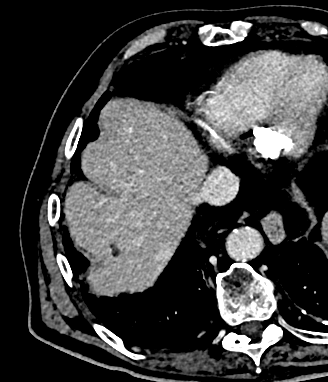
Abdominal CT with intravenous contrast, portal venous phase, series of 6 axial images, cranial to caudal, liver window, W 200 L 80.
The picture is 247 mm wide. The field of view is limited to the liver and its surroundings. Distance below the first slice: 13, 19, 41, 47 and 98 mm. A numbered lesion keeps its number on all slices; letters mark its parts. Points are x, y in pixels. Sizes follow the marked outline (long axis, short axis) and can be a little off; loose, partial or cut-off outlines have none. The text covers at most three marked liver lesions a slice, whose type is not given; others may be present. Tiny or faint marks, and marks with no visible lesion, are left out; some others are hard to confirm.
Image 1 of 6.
(1) A hypoattenuating lesion is seen in the right liver lobe. Position: (115, 252).
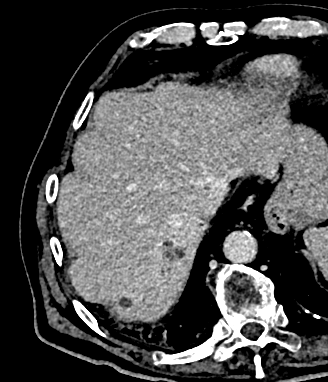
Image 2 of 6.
This slice shows two marked liver lesions. (2) Ovoid poorly enhancing, hypoattenuating focal lesion, in the right hepatic lobe, at (172, 253). This slice passes near its upper end. (3) Hypoattenuating lesion, 1.0 x 0.8 cm, in the right lobe, toward the back, at (124, 302). Lesion 2 is hypoattenuating to the liver parenchyma by about 50 HU (60 versus 110 HU).
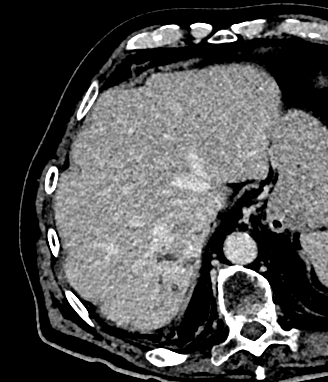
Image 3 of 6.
This slice shows three marked areas, which belong to two liver lesions. (2a) Hypoattenuating part in the right hepatic lobe, at (173, 253). It is larger on the slices below. (2b) Hypoattenuating part, in the liver, at (180, 225). This slice passes near its upper end. (4) Hypoattenuating focal lesion, 0.6 cm, in the right lobe, posteriorly, at (175, 289). At this size, lesion 4 is too small to characterize. Part 2a is hypoattenuating to the liver parenchyma by about 30 HU (85 versus 115 HU).
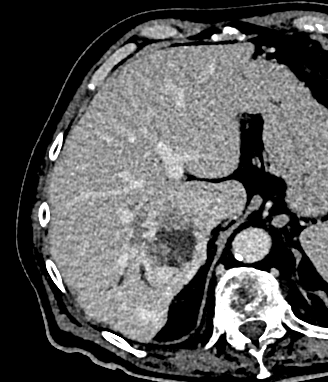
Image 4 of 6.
Two marked liver lesions are seen on this slice. (2) Hypoattenuating lesion, mainly in the right lobe, at (174, 245). (5) Hypoattenuating lesion in the right liver lobe, at (140, 219). Lesion 2's attenuation is about 60 HU; the adjacent liver is about 110 HU. It is partially enhancing, ranging from about 20 to 100 HU.
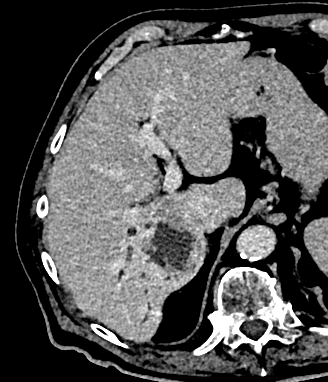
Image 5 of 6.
(2) There is a lobulated hypoattenuating mass mainly in the right lobe. Its attenuation is about 40 HU; the adjacent liver is about 110 HU. It is partially enhancing, ranging from about 15 to 105 HU. Location on the image: (173, 245).
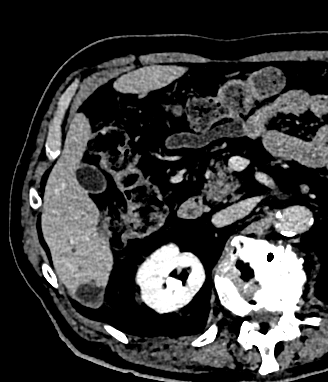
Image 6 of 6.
(6) Hypoattenuating lesion in the right lobe, toward the back, subcapsular, about 2.1 x 1.7 cm. Its attenuation is about 20 HU; the adjacent liver is about 100 HU.
Conclusion: The scan holds six marked liver lesions in the right lobe.